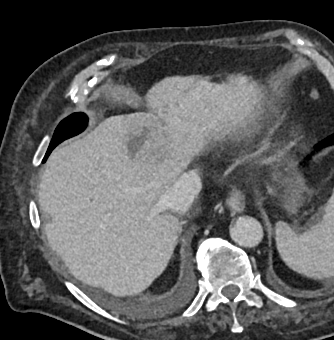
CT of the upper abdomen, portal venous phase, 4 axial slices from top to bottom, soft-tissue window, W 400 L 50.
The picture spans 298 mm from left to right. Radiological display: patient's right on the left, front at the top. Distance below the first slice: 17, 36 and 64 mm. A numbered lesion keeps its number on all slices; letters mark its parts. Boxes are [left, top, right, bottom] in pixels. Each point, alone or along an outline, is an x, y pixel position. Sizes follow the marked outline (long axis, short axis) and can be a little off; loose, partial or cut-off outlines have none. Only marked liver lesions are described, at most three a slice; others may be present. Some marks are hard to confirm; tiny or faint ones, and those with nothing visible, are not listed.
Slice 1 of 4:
(1) This slice shows a rounded hypoattenuating mass in the liver. It is larger on the slices below. It is hypoattenuating to the liver parenchyma by about 25 HU (75 versus 100 HU). It enhances only in part, measuring from about 30 to 95 HU. Position: (152, 144).
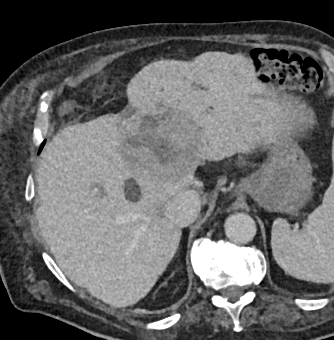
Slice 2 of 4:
Two focal liver lesions are marked on this slice. (1) Rounded hypoattenuating mass lesion, 80 by 72 mm, in the liver, within [119, 102, 204, 186]. (2) Oval hypoattenuating lesion, 21 by 15 mm, in the right liver lobe, within [124, 179, 141, 201]. Lesion 1 is hypoattenuating to the liver parenchyma by about 35 HU (65 versus 100 HU). It is partially enhancing, ranging from about 30 to 90 HU.
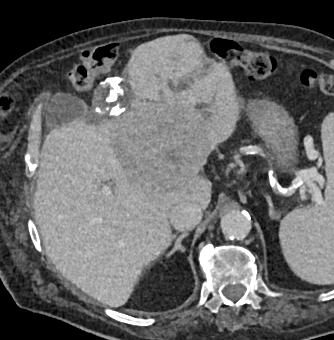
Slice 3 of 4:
(1) A large hypoattenuating mass lesion is seen in the liver. It measures about 75 HU against about 100 HU in the liver around it. Its attenuation is heterogeneous, from about 40 to 105 HU. Position: (161, 146).
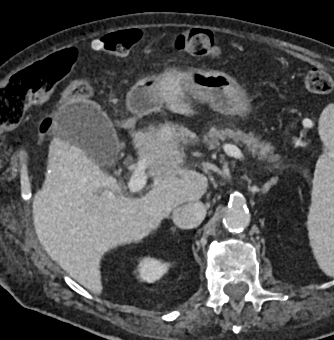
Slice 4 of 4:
(1) Hypoattenuating lesion in the liver. This slice passes near its lower end. It measures about 85 HU against about 110 HU in the liver around it. Location on the image: (158, 148).
IMPRESSION: Two liver lesions are marked in the scan in both lobes.